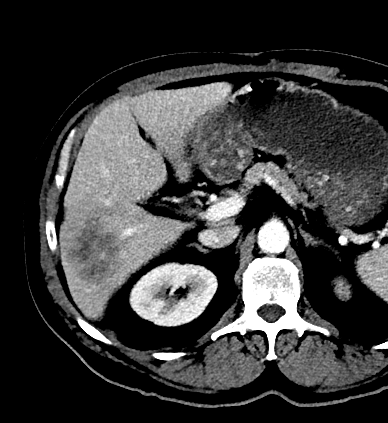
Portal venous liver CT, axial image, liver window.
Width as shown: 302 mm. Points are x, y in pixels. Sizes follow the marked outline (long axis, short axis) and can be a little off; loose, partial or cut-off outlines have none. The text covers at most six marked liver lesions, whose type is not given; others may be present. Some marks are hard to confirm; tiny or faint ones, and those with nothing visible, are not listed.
FINDINGS: Hypoattenuating lesion in the right hepatic lobe, about 5.4 x 4.3 cm. It is hypoattenuating to the liver parenchyma by about 25 HU (60 versus 85 HU).
Conclusion: Hypoattenuating lesion in the right hepatic lobe, up to 5.4 cm here.